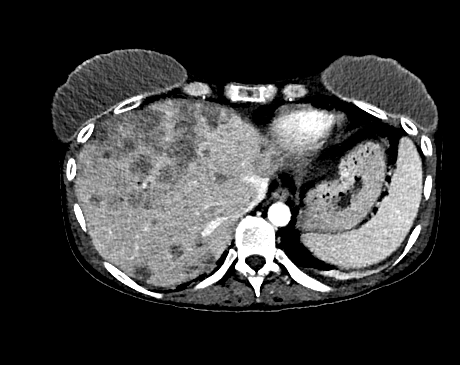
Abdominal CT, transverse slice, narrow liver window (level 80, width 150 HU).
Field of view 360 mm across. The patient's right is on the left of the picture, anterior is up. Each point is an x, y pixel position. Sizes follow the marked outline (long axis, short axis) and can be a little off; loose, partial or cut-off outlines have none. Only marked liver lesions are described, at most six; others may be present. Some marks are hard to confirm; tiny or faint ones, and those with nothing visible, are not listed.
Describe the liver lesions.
This slice shows at least eight marked areas, which belong to at least six liver lesions. (1a) Large hypoattenuating part, mostly in the right hepatic lobe, at (152, 132). (1b) Mildly hypoattenuating part in the right hepatic lobe, at (134, 199). (2) 15 x 14 mm rounded hypoattenuating focal lesion in the right hepatic lobe, toward the back, at (141, 274). (3) 10 x 10 mm round hypoattenuating lesion in the right hepatic lobe, posteriorly, at (176, 250). (4) Round hypoattenuating lesion, 10 x 9 mm, in the liver, at (209, 258). (1c) Hypoattenuating part, 10 x 7 mm, in the right lobe, at (95, 199).
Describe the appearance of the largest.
Part 1a is hypoattenuating to the liver parenchyma by about 20 HU (75 versus 95 HU). Its outline is notched, as when neighboring lesions touch.